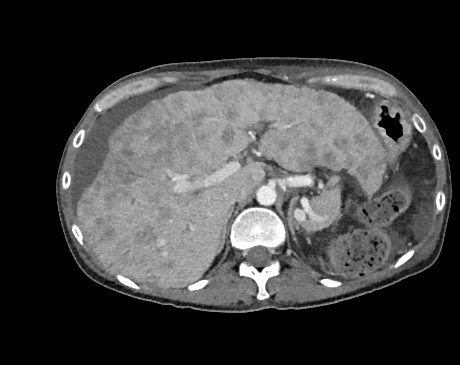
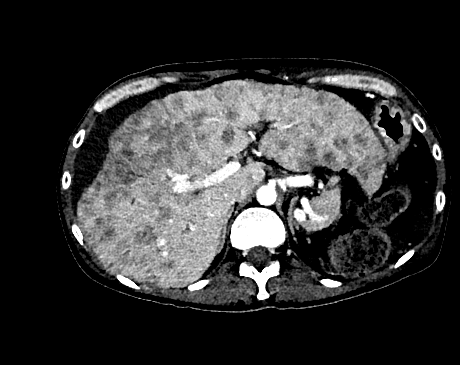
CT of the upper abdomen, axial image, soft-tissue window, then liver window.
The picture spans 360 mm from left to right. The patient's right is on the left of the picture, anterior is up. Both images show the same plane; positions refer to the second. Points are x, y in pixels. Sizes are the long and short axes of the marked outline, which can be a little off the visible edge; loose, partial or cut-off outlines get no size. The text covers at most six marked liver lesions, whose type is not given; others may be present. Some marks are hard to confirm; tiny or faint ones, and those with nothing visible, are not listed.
- Findings: There are at least nine marked areas on this slice; they are parts of at least five liver lesions. (1a) Large mildly hypoattenuating part, mostly in the right hepatic lobe, at (150, 147). (2) Large slightly hypoattenuating lesion, mostly in the left hepatic lobe, at (361, 153). (1b) 19 by 16 mm round hypoattenuating part in the right hepatic lobe, toward the back, at (146, 235). (3) 14 by 10 mm ovoid hypoattenuating focal lesion in the liver, at (228, 134). (1c) 11 by 10 mm hypoattenuating part in the right liver lobe, at (164, 213). (1d) 10 by 9 mm rounded hypoattenuating part in the left lobe, at (231, 115).
- Appearance: Part 1a's attenuation is about 85 HU; the adjacent liver is about 100 HU. It may consist of adjoining lesions.
- Impression: Multiple liver lesions in both lobes. All are hypoattenuating to the liver.